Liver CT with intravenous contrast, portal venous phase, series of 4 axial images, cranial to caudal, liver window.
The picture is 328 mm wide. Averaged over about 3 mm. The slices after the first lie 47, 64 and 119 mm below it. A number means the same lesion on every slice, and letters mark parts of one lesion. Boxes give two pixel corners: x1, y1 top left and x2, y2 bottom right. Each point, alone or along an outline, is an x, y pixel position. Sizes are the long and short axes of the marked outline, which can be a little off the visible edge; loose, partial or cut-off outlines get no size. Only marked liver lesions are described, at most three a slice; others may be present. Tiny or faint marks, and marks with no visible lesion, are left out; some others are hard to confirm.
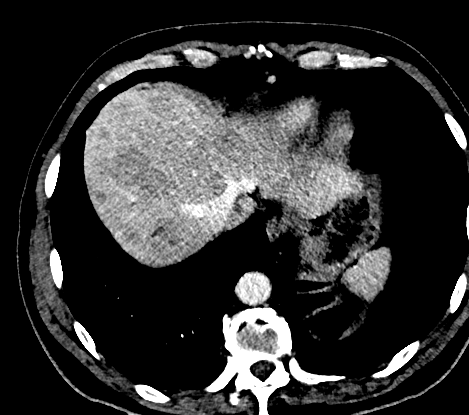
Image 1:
This slice shows at least four marked liver lesions. (1) 48 by 28 mm oval slightly hypoattenuating mass mostly in the right hepatic lobe, within x1=102 y1=146 x2=166 y2=197. (2) 24 by 20 mm round hypoattenuating lesion mostly in the right hepatic lobe, within x1=151 y1=219 x2=182 y2=247. (3) Hypoattenuating lesion, 9 by 7 mm, in the right lobe, within x1=94 y1=192 x2=105 y2=201. At this size, lesion 3 is too small to characterize. Lesion 1's attenuation is about 90 HU; the adjacent liver is about 105 HU.
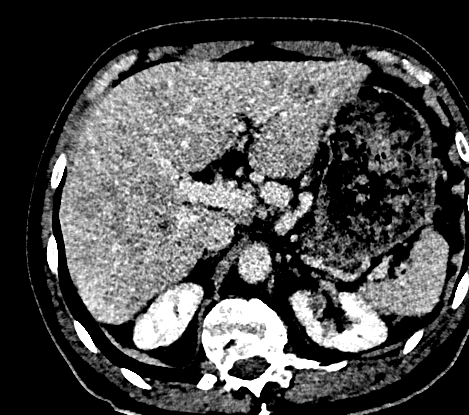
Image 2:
This slice shows at least six marked liver lesions. (4) Large slightly hypoattenuating lesion, mainly in the right lobe, at (137, 224). (5) Lobulated faintly hypoattenuating lesion in the liver, at (166, 108). (6) Hypoattenuating lesion in the left liver lobe, at (294, 162). Lesion 4 is hypoattenuating to the liver parenchyma by about 15 HU (85 versus 100 HU). Its outline is notched, as when neighboring lesions touch.
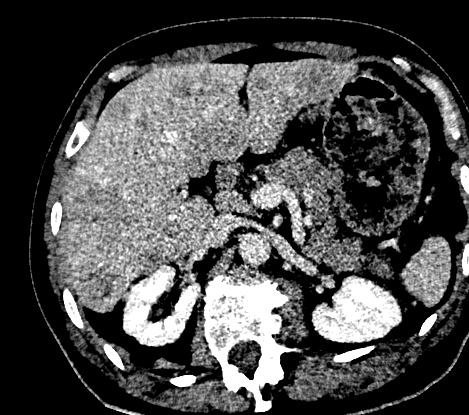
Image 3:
There are at least seven marked areas on this slice; they are parts of at least six liver lesions. (4a) Lobulated faintly hypoattenuating part, in the right lobe, at (113, 216). (7) 31 by 28 mm round hypoattenuating mass lesion in the right hepatic lobe, within x1=78 y1=263 x2=120 y2=301. (5) Faintly hypoattenuating lesion, 35 by 18 mm, in the left liver lobe, within x1=173 y1=70 x2=222 y2=97. Part 4a's attenuation is about 90 HU; the adjacent liver is about 100 HU. Its outline is notched, as when neighboring lesions touch.
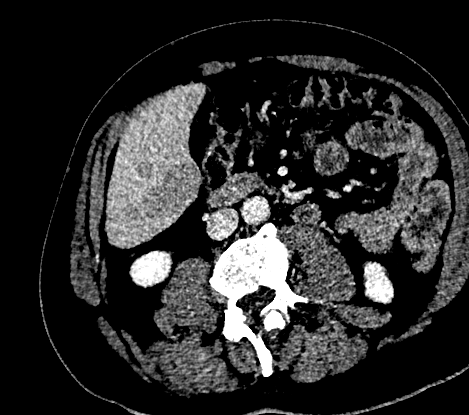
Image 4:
Two focal liver lesions are marked on this slice. (8) Hypoattenuating mass, 58 by 26 mm, in the liver, outline 181,165 192,167 195,172 196,180 191,197 179,209 161,217 147,218 141,221 130,219 126,215 126,210 129,207 141,206 144,199 165,172. (9) Round hypoattenuating lesion, 13 by 11 mm, in the right liver lobe, within x1=137 y1=163 x2=153 y2=178. Lesion 8 measures about 80 HU against about 105 HU in the liver around it.
Conclusion: The scan holds more than 15 marked liver lesions in both lobes.